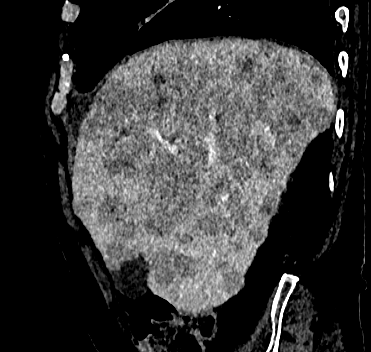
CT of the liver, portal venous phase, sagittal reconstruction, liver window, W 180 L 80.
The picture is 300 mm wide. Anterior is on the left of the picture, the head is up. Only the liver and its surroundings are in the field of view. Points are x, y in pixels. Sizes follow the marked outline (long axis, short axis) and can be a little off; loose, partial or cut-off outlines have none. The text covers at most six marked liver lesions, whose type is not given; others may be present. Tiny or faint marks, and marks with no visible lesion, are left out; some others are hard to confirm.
On this image: This plane shows at least four marked areas, which belong to at least three liver lesions. (1a) Large hypoattenuating part in the right hepatic lobe, at (273, 94). (1b) Large hypoattenuating part, in the right hepatic lobe, at (106, 128). (2) Hypoattenuating focal lesion, 17 x 13 mm, in the right liver lobe, abutting the liver capsule, at (233, 282). (3) Round hypoattenuating lesion, 11 x 10 mm, in the right lobe, at (219, 265). Part 1a is hypoattenuating to the liver parenchyma by about 20 HU (75 versus 95 HU). It may consist of adjoining lesions.
Summary: Multiple liver lesions in the right lobe. All are hypoattenuating to the liver.